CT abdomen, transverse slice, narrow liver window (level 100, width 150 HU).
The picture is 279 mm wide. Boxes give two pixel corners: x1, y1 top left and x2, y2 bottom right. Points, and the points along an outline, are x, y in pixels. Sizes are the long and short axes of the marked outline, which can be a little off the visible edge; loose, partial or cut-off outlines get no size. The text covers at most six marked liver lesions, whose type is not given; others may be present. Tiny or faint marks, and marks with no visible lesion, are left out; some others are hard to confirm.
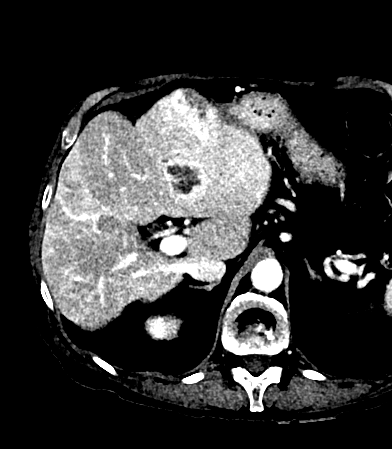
FINDINGS: Two focal liver lesions are marked on this slice. (1) Lesion, in the left liver lobe, abutting the liver capsule, at (190, 99). (2) 2.5 x 2.0 cm hypoattenuating lesion in the liver, within x1=168 y1=165 x2=199 y2=193. Lesion 1's attenuation is heterogeneous, from about 85 to 175 HU.
Impression: Multiple liver lesions.